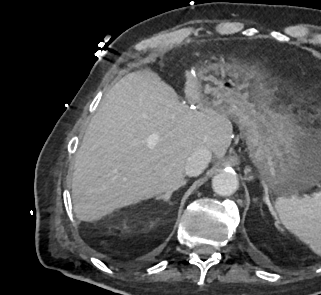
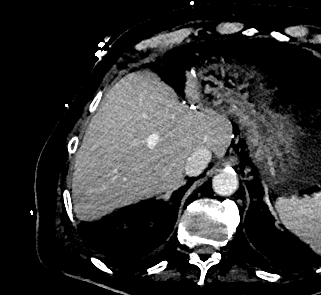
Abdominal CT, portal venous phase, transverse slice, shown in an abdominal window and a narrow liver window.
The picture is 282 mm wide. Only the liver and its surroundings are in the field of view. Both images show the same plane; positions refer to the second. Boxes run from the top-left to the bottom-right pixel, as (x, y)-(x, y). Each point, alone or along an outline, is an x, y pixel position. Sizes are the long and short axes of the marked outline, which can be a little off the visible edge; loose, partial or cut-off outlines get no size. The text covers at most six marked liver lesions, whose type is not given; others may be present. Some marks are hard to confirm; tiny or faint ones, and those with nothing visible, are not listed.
No liver lesion is outlined on this slice.